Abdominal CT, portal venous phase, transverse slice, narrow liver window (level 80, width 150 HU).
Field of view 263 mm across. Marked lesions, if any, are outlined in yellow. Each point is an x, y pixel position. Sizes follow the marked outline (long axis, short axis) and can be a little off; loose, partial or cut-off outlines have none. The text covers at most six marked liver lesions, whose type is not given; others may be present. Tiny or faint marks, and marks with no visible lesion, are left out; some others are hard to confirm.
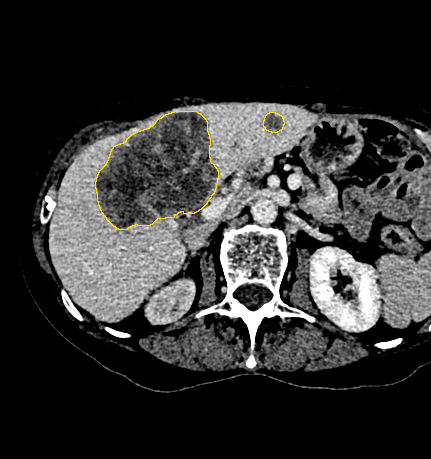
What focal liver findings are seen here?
Two focal liver lesions are marked on this slice. (1) Poorly enhancing, hypoattenuating lesion, 8.6 x 6.4 cm, mostly in the right hepatic lobe, at (158, 172). (2) 1.2 x 1.2 cm hypoattenuating, poorly enhancing lesion in the left lobe, at (273, 122).
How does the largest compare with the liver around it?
Lesion 1 measures about 45 HU against about 100 HU in the liver around it.